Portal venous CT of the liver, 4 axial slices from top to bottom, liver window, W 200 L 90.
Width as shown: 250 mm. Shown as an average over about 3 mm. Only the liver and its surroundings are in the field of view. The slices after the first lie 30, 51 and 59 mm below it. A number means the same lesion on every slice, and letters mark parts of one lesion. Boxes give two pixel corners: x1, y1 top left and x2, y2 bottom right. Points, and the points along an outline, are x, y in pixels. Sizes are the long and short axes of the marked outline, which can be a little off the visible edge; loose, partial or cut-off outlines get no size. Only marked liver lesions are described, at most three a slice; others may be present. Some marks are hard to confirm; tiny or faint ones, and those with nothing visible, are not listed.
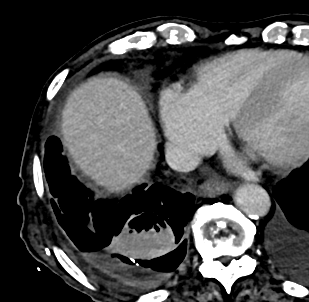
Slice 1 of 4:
No liver lesion is outlined on this slice.
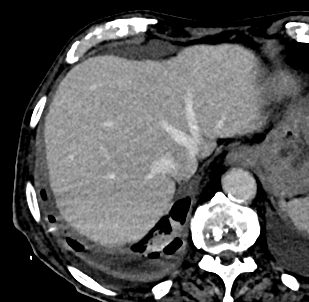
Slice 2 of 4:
No focal liver lesion is marked on this slice.
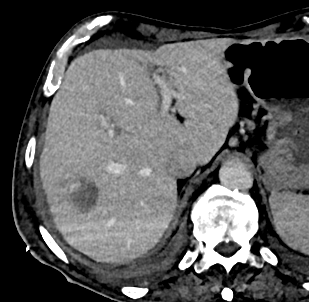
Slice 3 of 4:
(1) A round hypoattenuating focal lesion is seen in the right liver lobe; it measures about 27 by 24 mm on this slice. Its attenuation is about 65 HU; the adjacent liver is about 105 HU. It lies within x1=69 y1=178 x2=98 y2=211.
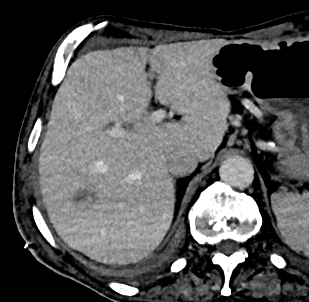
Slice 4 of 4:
(1) A hypoattenuating lesion is seen in the right hepatic lobe. It is hypoattenuating to the liver parenchyma by about 30 HU (75 versus 105 HU). Position: (86, 196).
IMPRESSION: The scan holds one marked liver lesion in the right lobe.